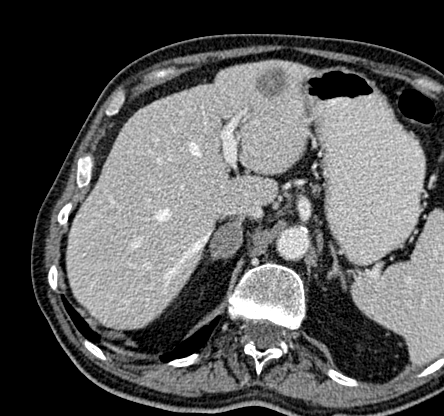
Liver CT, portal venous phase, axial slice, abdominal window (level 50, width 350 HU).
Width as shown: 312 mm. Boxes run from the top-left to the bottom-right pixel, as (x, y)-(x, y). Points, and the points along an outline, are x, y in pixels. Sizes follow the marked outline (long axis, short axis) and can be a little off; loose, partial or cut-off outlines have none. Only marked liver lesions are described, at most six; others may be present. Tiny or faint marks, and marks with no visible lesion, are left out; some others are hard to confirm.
- Findings: There is a round hypoattenuating, poorly enhancing focal lesion in the left lobe. This slice passes near its lower end.
- Appearance: It is hypoattenuating to the liver parenchyma by about 65 HU (50 versus 115 HU). It is well defined.
- Position: (273, 82).
- Impression: Round hypoattenuating, poorly enhancing focal lesion in the left lobe on this slice.